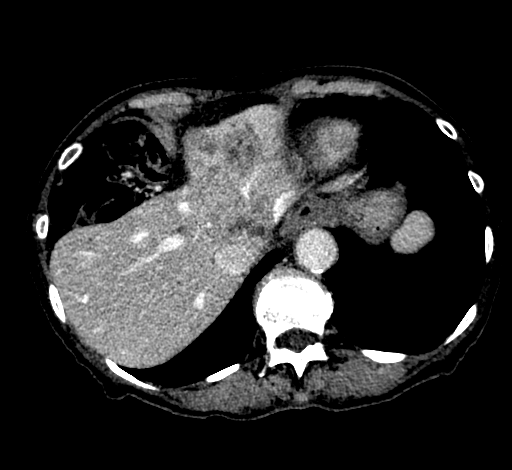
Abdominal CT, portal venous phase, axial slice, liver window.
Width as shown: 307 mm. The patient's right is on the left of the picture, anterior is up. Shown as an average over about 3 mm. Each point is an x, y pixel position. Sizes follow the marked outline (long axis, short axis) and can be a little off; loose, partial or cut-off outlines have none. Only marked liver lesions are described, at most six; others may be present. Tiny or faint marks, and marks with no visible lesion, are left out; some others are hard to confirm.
This slice shows two marked liver lesions. (1) Hypoattenuating lesion in the liver, at (236, 146). (2) Hypoattenuating lesion in the liver, at (254, 227). Lesion 1 is hypoattenuating to the liver parenchyma by about 20 HU (90 versus 110 HU). It enhances unevenly, from about 65 to 125 HU.